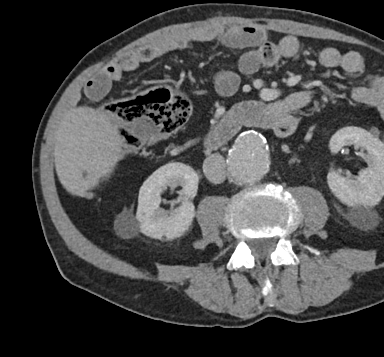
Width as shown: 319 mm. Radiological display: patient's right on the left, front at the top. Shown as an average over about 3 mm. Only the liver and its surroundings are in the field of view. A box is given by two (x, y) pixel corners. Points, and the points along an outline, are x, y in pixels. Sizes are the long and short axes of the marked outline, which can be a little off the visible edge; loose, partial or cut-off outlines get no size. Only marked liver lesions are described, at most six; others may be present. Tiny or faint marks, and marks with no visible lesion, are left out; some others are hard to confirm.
Abdominal CT with intravenous contrast, portal venous phase, transverse slice, soft-tissue window, W 400 L 40.
FINDINGS: This slice shows a hypoattenuating focal lesion in the right hepatic lobe, about 7 by 5 mm. At this size it is too small to characterize. Its outline runs through (83, 171) (87, 172) (87, 176) (85, 178) (83, 178) (82, 176).
IMPRESSION: Hypoattenuating focal lesion in the right hepatic lobe, up to 7 mm here.